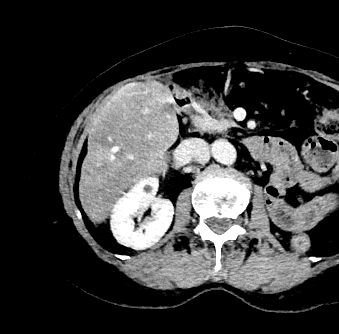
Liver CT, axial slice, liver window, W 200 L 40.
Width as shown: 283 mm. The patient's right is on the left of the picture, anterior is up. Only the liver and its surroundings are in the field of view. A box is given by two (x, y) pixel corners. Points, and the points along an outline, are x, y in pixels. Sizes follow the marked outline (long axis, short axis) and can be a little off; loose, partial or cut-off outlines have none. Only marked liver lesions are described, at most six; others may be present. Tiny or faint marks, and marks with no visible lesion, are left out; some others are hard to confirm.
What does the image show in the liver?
A hypoattenuating lesion is seen in the right hepatic lobe. It is larger on the slices above.
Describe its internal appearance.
It is hypoattenuating to the liver parenchyma by about 20 HU (50 versus 70 HU).
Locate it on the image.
It lies at (101, 139).